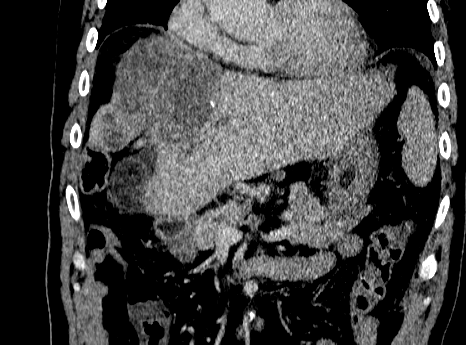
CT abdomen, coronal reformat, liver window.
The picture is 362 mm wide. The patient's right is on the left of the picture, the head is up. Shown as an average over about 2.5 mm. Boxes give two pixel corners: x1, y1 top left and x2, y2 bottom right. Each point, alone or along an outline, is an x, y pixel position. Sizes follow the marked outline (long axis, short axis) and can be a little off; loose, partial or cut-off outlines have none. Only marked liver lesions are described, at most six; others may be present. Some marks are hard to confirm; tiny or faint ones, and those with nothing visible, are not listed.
FINDINGS: Hypoattenuating lesion mainly in the right lobe, about 10.9 x 8.4 cm. Its attenuation is about 45 HU; the adjacent liver is about 65 HU. It lies within x1=98 y1=40 x2=221 y2=150.
IMPRESSION: Hypoattenuating lesion, 10.9 cm, mainly in the right lobe.